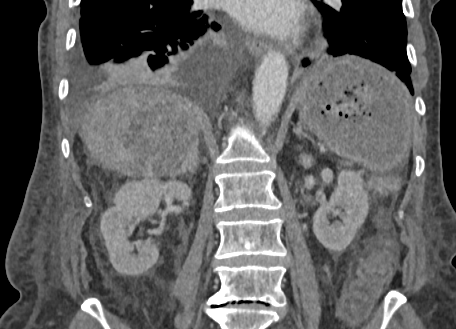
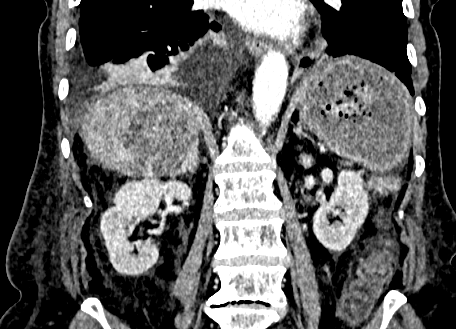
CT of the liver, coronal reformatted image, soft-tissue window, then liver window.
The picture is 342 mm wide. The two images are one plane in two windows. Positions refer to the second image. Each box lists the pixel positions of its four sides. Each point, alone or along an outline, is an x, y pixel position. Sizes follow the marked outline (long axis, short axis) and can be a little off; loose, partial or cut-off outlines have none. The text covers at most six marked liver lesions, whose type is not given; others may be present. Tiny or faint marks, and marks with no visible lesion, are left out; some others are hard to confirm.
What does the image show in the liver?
A large faintly hypoattenuating mass lesion is seen in the right liver lobe.
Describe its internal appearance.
Its attenuation is about 45 HU; the adjacent liver is about 60 HU.
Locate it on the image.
Location on the image: (161, 134).